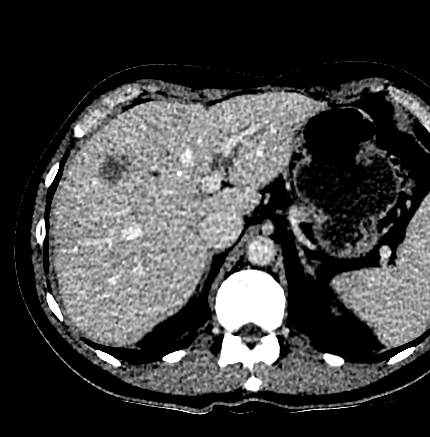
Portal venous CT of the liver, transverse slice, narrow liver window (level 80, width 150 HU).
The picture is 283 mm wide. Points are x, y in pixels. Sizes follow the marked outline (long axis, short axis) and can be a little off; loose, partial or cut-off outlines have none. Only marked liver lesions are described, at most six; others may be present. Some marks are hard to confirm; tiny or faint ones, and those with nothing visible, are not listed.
Description: This slice shows a hypoattenuating, poorly enhancing lesion in the right liver lobe. This slice passes near its lower end. It is hypoattenuating to the liver parenchyma by about 45 HU (55 versus 100 HU). Location on the image: (114, 168).
Impression: Hypoattenuating, poorly enhancing lesion in the right liver lobe on this slice.